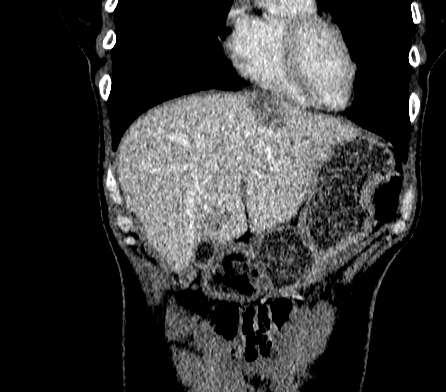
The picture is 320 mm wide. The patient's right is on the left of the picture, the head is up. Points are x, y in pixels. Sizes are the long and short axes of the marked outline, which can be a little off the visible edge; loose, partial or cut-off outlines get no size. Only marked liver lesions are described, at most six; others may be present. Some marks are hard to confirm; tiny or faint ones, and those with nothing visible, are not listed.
CT of the liver, portal venous phase, coronal reconstruction, liver window, W 160 L 80.
FINDINGS: Two marked liver lesions are seen on this plane. (1) 34 x 25 mm oval hypoattenuating lesion in the left lobe, at (269, 107). (2) Hypoattenuating focal lesion in the liver, at (213, 219). Lesion 1 is hypoattenuating to the liver parenchyma by about 35 HU (70 versus 105 HU).
Conclusion: Two liver lesions on this plane.